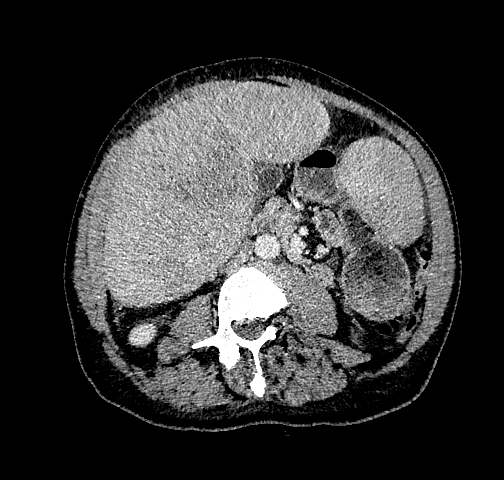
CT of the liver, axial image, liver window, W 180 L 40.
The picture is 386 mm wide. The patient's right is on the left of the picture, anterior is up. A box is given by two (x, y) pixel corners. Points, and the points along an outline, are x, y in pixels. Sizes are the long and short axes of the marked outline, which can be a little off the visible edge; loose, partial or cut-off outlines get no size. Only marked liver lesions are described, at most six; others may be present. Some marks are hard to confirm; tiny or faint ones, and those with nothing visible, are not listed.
A faintly hypoattenuating mass lesion is seen in the liver. Its attenuation is about 50 HU; the adjacent liver is about 60 HU. Location on the image: (212, 185).